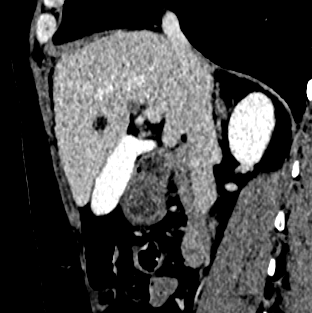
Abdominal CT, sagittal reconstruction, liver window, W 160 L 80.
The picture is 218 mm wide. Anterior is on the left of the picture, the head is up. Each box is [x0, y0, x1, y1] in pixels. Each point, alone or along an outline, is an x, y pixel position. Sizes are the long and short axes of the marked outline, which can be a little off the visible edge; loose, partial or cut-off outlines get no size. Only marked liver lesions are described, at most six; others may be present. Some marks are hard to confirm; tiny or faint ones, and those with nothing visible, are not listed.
There is an ovoid hypoattenuating focal lesion in the liver, measuring about 12 x 9 mm. It measures about 10 HU against about 105 HU in the liver around it. It is well circumscribed. Its edge follows 99,116 103,116 106,119 106,123 102,131 97,131 93,125.